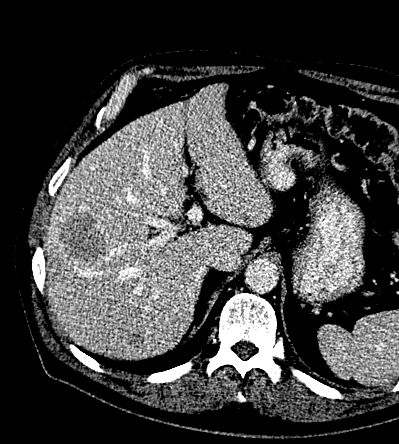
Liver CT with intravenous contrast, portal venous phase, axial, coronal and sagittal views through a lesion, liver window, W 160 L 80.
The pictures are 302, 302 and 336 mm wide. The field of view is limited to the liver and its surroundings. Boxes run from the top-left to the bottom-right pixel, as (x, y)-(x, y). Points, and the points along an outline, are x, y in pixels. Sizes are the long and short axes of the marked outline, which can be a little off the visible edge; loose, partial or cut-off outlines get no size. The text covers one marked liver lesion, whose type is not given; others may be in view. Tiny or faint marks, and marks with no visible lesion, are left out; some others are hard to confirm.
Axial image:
There is a rounded hypoattenuating mass in the right liver lobe, measuring about 39 x 33 mm. It measures about 75 HU against about 100 HU in the liver around it. Its outline runs through (80, 213) (86, 213) (95, 220) (97, 227) (103, 235) (105, 241) (104, 253) (94, 260) (84, 260) (71, 255) (65, 249) (63, 243) (59, 238) (61, 225) (70, 216).
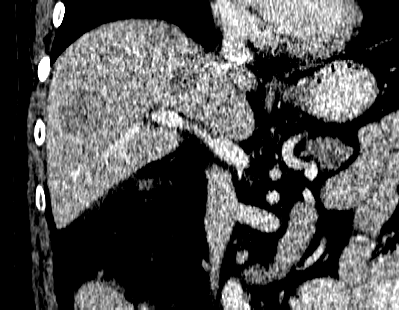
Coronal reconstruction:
39 x 33 mm. Outline: (79, 89) (95, 91) (103, 97) (105, 106) (99, 128) (91, 134) (73, 136) (63, 130) (58, 120) (58, 115) (59, 109) (65, 99).
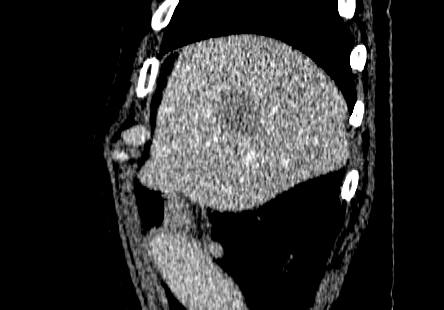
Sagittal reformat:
39 x 33 mm. Its edge follows (227, 89) (237, 89) (238, 91) (242, 91) (256, 103) (259, 109) (259, 120) (252, 134) (249, 134) (248, 136) (240, 136) (239, 134) (229, 134) (228, 132) (222, 130) (220, 123) (213, 112) (213, 107) (215, 101) (219, 98) (221, 93) (223, 91) (226, 91).
IMPRESSION: The lesion spans 37 mm transverse, 36 mm anteroposterior and 36 mm craniocaudal, volume about 23 mL.